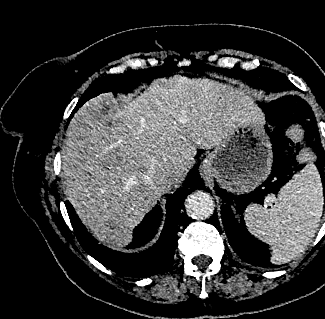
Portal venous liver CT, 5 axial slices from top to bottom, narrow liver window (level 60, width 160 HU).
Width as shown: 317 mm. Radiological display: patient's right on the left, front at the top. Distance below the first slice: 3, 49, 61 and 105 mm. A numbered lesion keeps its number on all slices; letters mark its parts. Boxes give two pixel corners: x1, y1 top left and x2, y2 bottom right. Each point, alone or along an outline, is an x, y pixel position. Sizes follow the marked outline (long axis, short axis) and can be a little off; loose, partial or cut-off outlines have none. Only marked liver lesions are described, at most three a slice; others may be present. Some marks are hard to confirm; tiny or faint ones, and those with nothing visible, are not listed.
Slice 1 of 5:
At least two marked liver lesions are seen on this slice. (1) Mildly hypoattenuating mass lesion mostly in the right hepatic lobe, at (106, 112). (2) Slightly hypoattenuating focal lesion, in the right liver lobe, at (113, 160). Lesion 1 measures about 55 HU against about 70 HU in the liver around it.
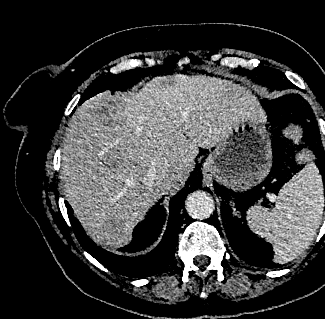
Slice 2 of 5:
This slice shows three marked liver lesions. (2) Mildly hypoattenuating lesion, mainly in the right lobe, at (114, 159). (1) Round faintly hypoattenuating lesion, 3.0 x 2.6 cm, mainly in the right lobe, within x1=89 y1=100 x2=118 y2=126. (3) Ovoid hypoattenuating focal lesion, 1.2 x 0.8 cm, in the left lobe, within x1=161 y1=78 x2=172 y2=85. Lesion 2 is hypoattenuating to the liver parenchyma by about 15 HU (60 versus 75 HU). Its outline is notched, as when neighboring lesions touch.
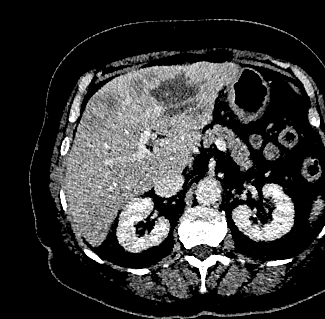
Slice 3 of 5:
There are at least three marked areas on this slice; they are parts of at least two liver lesions. (4a) 5.8 x 4.6 cm hypoattenuating, poorly enhancing part mostly in the left hepatic lobe, within x1=149 y1=73 x2=204 y2=119. (5) Faintly hypoattenuating lesion mostly in the right hepatic lobe, abutting the liver capsule, at (101, 110). (4b) Hypoattenuating part, 1.5 x 1.3 cm, in the liver, within x1=130 y1=80 x2=143 y2=94. Part 4a's attenuation is about 35 HU; the adjacent liver is about 80 HU.
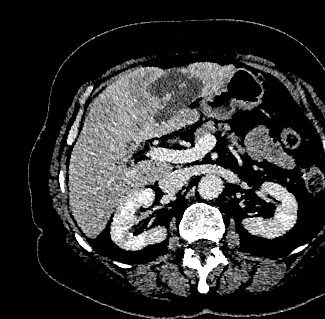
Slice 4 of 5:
This slice shows at least two marked liver lesions. (4) Large hypoattenuating lesion, mainly in the left lobe, at (172, 93). (6) Hypoattenuating focal lesion in the liver, at (138, 124).
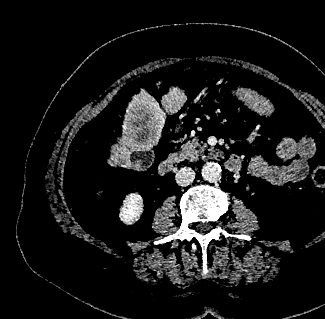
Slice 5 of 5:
(7) This slice shows a hypoattenuating lesion in the liver, abutting the liver capsule, about 4.2 x 3.3 cm. It measures about 60 HU against about 80 HU in the liver around it. Its bounding box is x1=126 y1=105 x2=161 y2=145.
Impression: These slices show seven marked liver lesions in both lobes.